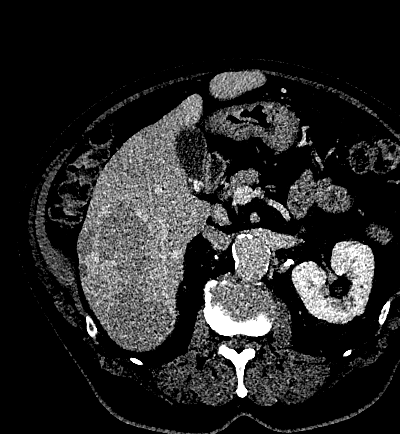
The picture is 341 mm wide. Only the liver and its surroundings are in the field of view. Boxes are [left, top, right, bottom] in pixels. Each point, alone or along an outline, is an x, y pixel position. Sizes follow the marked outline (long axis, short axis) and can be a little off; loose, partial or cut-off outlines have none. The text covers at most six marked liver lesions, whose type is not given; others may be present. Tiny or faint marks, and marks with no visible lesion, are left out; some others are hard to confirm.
Portal venous abdominal CT, axial image, narrow liver window (level 90, width 180 HU).
Findings: There is a large hypoattenuating lesion in the right liver lobe, abutting the liver capsule. Its attenuation is about 80 HU; the adjacent liver is about 100 HU. Position: (136, 310).
Impression: Large hypoattenuating lesion in the right liver lobe on this slice.